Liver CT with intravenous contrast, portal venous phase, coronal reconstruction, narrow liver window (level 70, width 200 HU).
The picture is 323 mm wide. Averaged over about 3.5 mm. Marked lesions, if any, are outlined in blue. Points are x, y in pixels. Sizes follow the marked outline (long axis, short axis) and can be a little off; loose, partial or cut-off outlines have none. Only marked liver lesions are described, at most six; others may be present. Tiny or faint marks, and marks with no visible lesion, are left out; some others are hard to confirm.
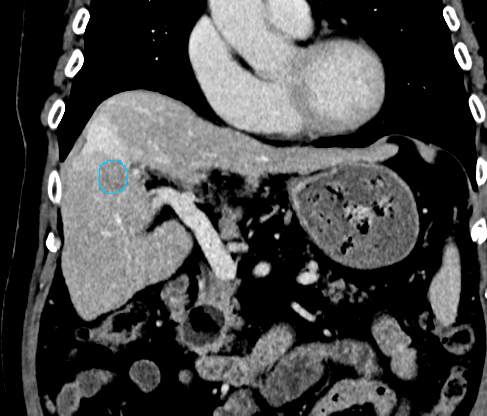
On this image: There is a round faintly hypoattenuating lesion in the right hepatic lobe, measuring about 2.2 x 1.9 cm. It is hypoattenuating to the liver parenchyma by about 15 HU (85 versus 100 HU).
Impression: Round faintly hypoattenuating lesion in the right hepatic lobe, 2.2 cm on this plane.